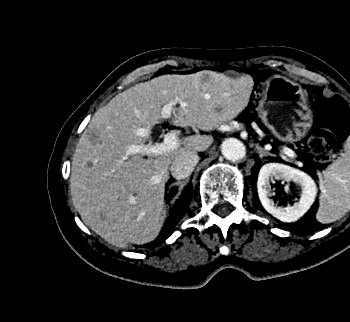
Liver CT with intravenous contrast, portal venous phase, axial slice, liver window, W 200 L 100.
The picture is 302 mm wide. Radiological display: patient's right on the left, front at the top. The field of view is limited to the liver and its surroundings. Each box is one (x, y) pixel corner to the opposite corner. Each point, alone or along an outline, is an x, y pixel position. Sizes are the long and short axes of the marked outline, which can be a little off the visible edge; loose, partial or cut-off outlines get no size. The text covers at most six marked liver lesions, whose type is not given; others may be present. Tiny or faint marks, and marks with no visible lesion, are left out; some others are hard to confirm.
On this image: At least four marked liver lesions are seen on this slice. (1) Mildly hypoattenuating focal lesion, in the left lobe, at (207, 79). (2) Round hypoattenuating lesion, 13 x 11 mm, in the right lobe, within (86, 130) to (99, 143). (3) 9 mm hypoattenuating lesion in the liver, within (214, 105) to (223, 113). (4) 5 mm hypoattenuating lesion in the right lobe, within (87, 162) to (92, 166). At this size, lesions 3 and 4 are too small to characterize. Lesion 1 is hypoattenuating to the liver parenchyma by about 10 HU (110 versus 120 HU).
Summary: Multiple liver lesions in both lobes. All are hypoattenuating to the liver.